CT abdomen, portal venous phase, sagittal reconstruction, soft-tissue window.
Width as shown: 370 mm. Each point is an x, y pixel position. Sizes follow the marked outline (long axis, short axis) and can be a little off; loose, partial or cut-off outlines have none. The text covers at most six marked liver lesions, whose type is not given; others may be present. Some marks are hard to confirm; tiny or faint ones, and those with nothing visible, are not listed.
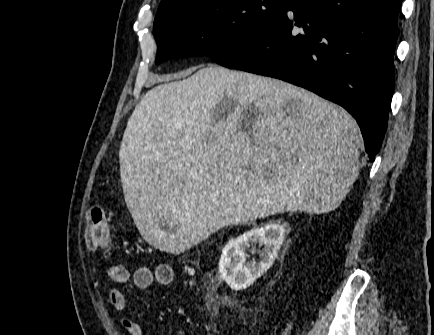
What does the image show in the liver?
At least two marked liver lesions are seen on this plane. (1) Large lobulated hypoattenuating mass lesion mainly in the right lobe, abutting the liver capsule, at (298, 145). (2) Poorly enhancing, hypoattenuating lesion, 21 x 17 mm, in the liver, at (169, 223).
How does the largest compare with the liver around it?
Lesion 1's attenuation is about 75 HU; the adjacent liver is about 95 HU. It enhances only in part, measuring from about 30 to 105 HU. Its outline is notched, as when neighboring lesions touch.